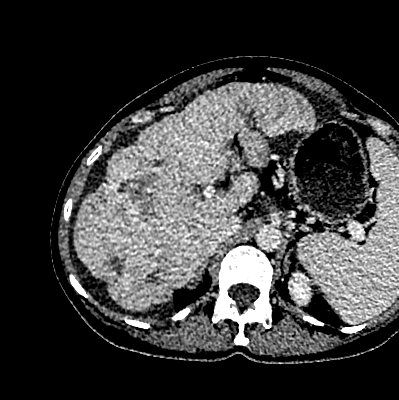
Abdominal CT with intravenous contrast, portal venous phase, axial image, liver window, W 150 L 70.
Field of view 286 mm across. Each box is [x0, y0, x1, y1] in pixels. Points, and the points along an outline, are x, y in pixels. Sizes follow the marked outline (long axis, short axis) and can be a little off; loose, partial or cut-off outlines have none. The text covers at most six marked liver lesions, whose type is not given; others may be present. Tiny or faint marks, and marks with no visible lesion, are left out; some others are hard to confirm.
Findings: There are at least four marked areas on this slice; they are parts of at least three liver lesions. (1a) Hypoattenuating part in the right lobe, at (136, 192). (2) Poorly enhancing, hypoattenuating lesion in the right liver lobe, at (113, 263). (3) 7 x 5 mm hypoattenuating lesion in the right hepatic lobe, outline 151,275 154,276 155,279 153,281 147,281 146,279. (1b) Hypoattenuating part, 6 mm, in the liver, outline 156,161 161,161 161,165 157,167 155,166 154,163. Part 1a is hypoattenuating to the liver parenchyma by about 25 HU (70 versus 95 HU). It enhances unevenly, from about 45 to 100 HU. Its outline is notched, as when neighboring lesions touch.
IMPRESSION: Multiple liver lesions. All are hypoattenuating to the liver.